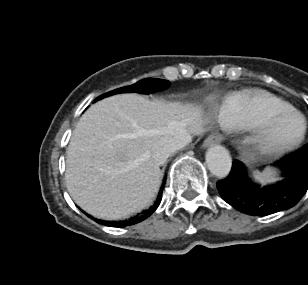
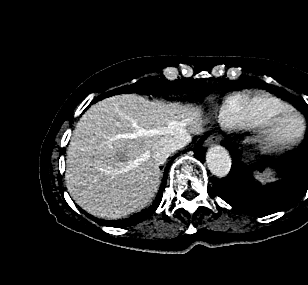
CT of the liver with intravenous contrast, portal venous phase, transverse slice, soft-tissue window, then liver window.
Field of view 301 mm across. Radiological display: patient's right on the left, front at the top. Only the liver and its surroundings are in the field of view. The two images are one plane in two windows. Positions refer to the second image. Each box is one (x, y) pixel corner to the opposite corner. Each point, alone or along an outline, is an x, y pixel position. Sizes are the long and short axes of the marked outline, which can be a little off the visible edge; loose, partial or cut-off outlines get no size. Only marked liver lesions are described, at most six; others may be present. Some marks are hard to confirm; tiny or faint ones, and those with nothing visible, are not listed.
There is a hypoattenuating focal lesion in the right liver lobe, measuring about 12 x 11 mm. It measures about 90 HU against about 110 HU in the liver around it. Its edge follows 121,151 125,151 127,154 128,157 125,161 120,161 117,158 117,153.